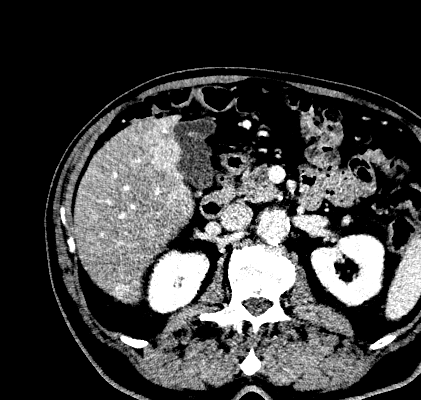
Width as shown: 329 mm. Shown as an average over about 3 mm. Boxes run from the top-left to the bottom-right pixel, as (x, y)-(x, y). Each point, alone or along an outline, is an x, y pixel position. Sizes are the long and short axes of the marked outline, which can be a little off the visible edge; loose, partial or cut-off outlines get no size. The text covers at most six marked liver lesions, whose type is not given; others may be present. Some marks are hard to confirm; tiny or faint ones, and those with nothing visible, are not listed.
CT of the liver, axial slice, liver window, W 160 L 50.
This slice shows two marked liver lesions. (1) Hyperattenuating lesion in the liver, at (165, 155). (2) 1.1 x 1.1 cm round hyperattenuating focal lesion in the right hepatic lobe, posteriorly, within (113, 284)-(126, 297). Lesion 1 measures about 95 HU against about 75 HU in the liver around it.